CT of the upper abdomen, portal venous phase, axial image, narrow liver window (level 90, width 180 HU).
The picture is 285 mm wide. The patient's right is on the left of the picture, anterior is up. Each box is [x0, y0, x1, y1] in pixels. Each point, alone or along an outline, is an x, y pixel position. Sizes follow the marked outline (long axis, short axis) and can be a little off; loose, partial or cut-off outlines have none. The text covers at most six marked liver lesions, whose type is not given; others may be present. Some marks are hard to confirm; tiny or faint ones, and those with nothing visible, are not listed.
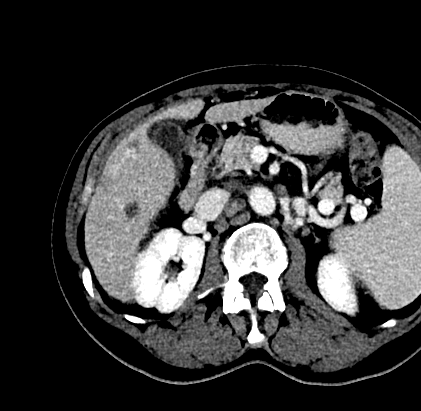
A poorly enhancing, hypoattenuating lesion is seen in the right liver lobe; it measures about 11 by 10 mm on this slice. It is hypoattenuating to the liver parenchyma by about 60 HU (50 versus 110 HU). Its margin is well defined. Its outline runs through 129,203 136,203 139,209 138,213 133,217 129,217 125,213 125,207.